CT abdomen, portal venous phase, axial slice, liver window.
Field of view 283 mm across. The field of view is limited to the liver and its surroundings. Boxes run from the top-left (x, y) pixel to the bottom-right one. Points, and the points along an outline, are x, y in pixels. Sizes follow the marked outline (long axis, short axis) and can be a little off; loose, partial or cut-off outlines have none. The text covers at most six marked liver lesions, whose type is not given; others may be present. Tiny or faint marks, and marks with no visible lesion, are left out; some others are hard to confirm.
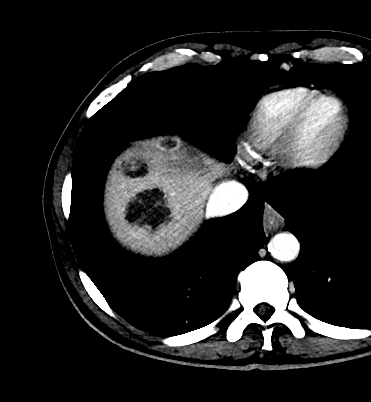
On this image: This slice shows three marked areas, which belong to two liver lesions. (1) Round hypoattenuating mass lesion, 35 x 32 mm, in the right hepatic lobe, within (125, 188) to (170, 230). (2a) Lobulated hypoattenuating part, in the right lobe, at (134, 166). This slice passes near its upper end. (2b) Rounded poorly enhancing, hypoattenuating part in the liver, subcapsular, at (168, 142). This slice passes near its upper end. Lesion 1 is hypoattenuating to the liver parenchyma by about 80 HU (40 versus 120 HU). Its margin is well defined.
Impression: Multiple liver lesions. All are hypoattenuating to the liver.